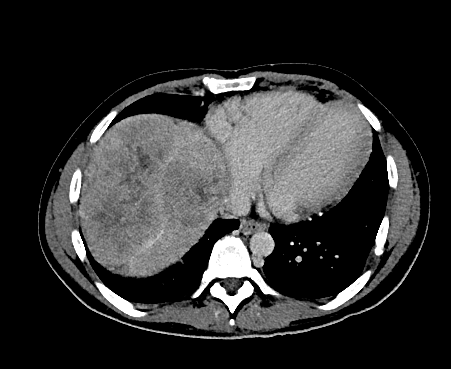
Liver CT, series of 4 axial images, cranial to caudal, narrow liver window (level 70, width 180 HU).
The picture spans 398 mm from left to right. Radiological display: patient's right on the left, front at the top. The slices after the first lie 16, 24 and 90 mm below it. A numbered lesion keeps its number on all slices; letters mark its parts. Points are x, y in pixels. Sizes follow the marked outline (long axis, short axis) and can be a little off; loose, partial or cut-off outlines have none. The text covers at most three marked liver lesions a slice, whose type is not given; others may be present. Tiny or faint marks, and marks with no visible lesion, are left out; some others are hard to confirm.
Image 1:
(1) Lobulated mildly hypoattenuating mass in the liver, about 14.1 x 11.3 cm overall. It is hypoattenuating to the liver parenchyma by about 15 HU (65 versus 80 HU). It may consist of adjoining lesions.
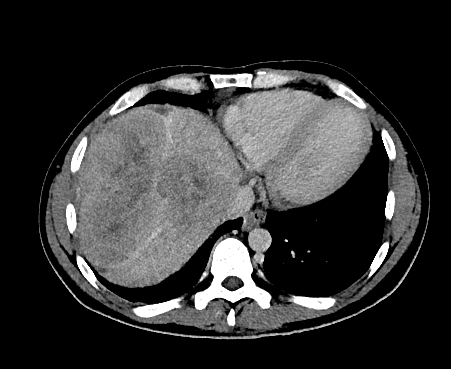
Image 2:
(1) A lobulated faintly hypoattenuating mass is seen in the liver; it measures about 15.1 x 11.6 cm overall on this slice. It measures about 70 HU against about 80 HU in the liver around it. Its outline is notched, as when neighboring lesions touch.
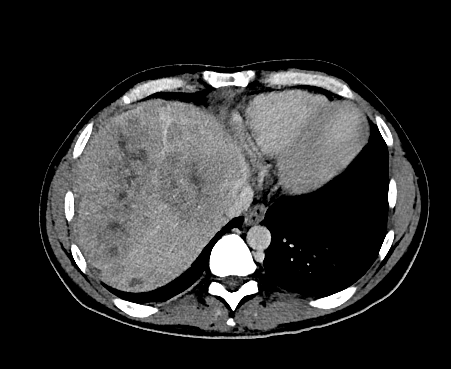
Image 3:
Two focal liver lesions are marked on this slice. (1) Large heterogeneous mass lesion in the liver, at (121, 172). (2) 1.2 x 1.0 cm rounded hypoattenuating lesion in the right liver lobe, toward the back, at (136, 283). Lesion 1 could be a cluster of lesions or two adjacent lesions that have merged.
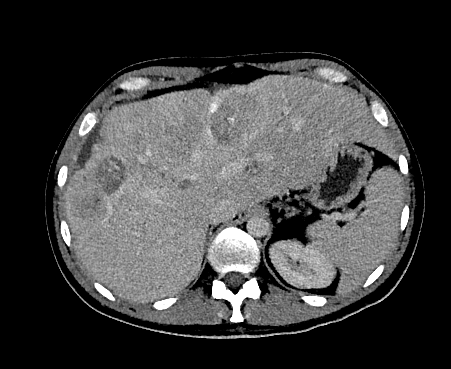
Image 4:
At least four marked liver lesions are seen on this slice. (1) Large oval heterogeneous mass lesion, in the right lobe, at (97, 191). This slice passes near its lower end. (3) 5.3 x 3.6 cm slightly hypoattenuating mass in the left lobe, at (237, 115). (4) Faintly hypoattenuating lesion, in the liver, at (181, 139).
IMPRESSION: Five marked liver lesions are seen on these slices in both lobes.